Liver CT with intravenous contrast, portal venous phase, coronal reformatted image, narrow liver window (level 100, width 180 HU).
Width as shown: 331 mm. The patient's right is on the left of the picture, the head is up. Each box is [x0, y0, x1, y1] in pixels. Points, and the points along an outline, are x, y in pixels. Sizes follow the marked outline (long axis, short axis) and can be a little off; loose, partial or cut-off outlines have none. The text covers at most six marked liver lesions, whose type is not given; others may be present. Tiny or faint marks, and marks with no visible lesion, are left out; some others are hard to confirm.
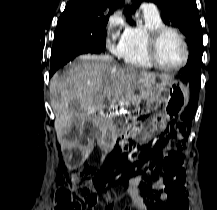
Findings: There are at least nine marked areas on this plane; they are parts of at least two liver lesions. (1a) Hypoattenuating part, 76 by 48 mm overall, mostly in the right hepatic lobe, outline 75,118 80,119 82,122 91,121 94,125 100,127 101,133 99,137 91,139 87,145 78,146 82,152 82,158 76,166 71,166 67,163 65,157 66,150 76,147 77,144 67,141 63,138 63,135 67,132. (1b) Hypoattenuating part in the left hepatic lobe, at (144, 107). (1c) Hypoattenuating part, 23 by 20 mm, in the liver, outline 115,117 124,117 125,119 125,126 123,129 118,130 116,128 116,126 114,124 114,118. (1d) 18 by 16 mm rounded hypoattenuating part in the right liver lobe, outline 73,100 77,100 79,102 79,107 77,109 73,109 69,107 69,102. (1e) Poorly enhancing, hypoattenuating part, in the liver, at (132, 108). (1f) Round hypoattenuating part, 12 by 10 mm, in the liver, outline 105,98 109,98 110,101 108,104 105,104 104,103 104,100. Part 1a is hypoattenuating to the liver parenchyma by about 35 HU (65 versus 100 HU). It may consist of adjoining lesions.
Impression: Multiple liver lesions in both lobes, up to 7.6 cm here. All are hypoattenuating to the liver.